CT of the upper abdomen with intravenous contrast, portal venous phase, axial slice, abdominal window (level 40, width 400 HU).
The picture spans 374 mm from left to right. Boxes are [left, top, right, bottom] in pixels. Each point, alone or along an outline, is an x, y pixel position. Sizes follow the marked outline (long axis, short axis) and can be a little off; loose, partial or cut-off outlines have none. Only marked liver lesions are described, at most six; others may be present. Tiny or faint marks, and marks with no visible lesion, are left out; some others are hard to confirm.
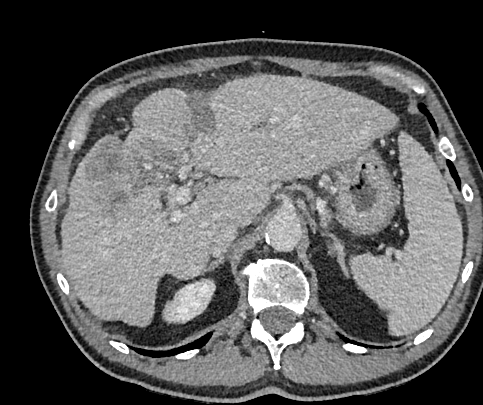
On this image: One marked liver lesion appears as three separate parts on this slice. (1a) Large lobulated hypoattenuating part, in the right liver lobe, abutting the liver capsule, at (108, 164). (1b) Hypoattenuating, poorly enhancing part, in the liver, at (202, 120). (1c) Poorly enhancing, hypoattenuating part, in the right hepatic lobe, at (157, 155). Part 1a's attenuation is about 60 HU; the adjacent liver is about 90 HU. It enhances only in part, measuring from about 25 to 95 HU. Its outline is notched, as when neighboring lesions touch.